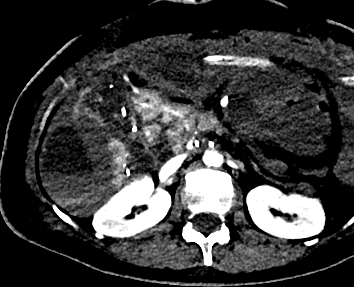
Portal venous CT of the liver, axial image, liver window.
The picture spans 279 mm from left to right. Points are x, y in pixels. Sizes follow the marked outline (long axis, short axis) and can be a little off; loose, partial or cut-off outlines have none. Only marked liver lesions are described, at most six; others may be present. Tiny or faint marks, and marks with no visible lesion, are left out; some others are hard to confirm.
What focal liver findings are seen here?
A large mass is seen in the right liver lobe, subcapsular.
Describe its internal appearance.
It is partially enhancing, ranging from about 20 to 90 HU.
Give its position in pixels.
Position: (80, 164).